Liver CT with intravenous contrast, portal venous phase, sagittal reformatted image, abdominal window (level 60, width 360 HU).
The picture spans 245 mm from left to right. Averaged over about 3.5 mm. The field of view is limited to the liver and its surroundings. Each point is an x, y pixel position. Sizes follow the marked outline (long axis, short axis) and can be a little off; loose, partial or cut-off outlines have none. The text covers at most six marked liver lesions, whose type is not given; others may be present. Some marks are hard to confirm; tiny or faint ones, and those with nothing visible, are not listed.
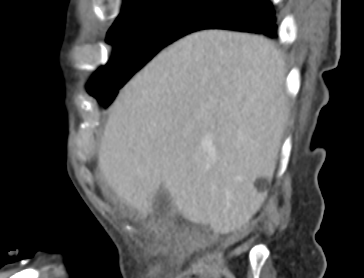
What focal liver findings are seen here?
Round hypoattenuating lesion in the right liver lobe, posteriorly, about 11 by 10 mm.
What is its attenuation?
It is hypoattenuating to the liver parenchyma by about 100 HU (10 versus 110 HU). It is well circumscribed.
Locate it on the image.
Position: (261, 184).